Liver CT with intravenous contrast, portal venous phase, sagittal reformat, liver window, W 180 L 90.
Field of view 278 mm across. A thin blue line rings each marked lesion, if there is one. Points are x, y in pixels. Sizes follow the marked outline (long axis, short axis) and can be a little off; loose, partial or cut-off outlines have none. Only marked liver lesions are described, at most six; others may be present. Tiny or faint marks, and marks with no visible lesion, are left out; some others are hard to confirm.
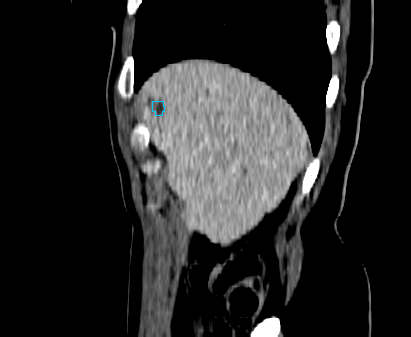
Description: There is an oval hypoattenuating lesion in the right lobe, toward the front, measuring about 1.0 x 0.7 cm. Its attenuation is about 40 HU; the adjacent liver is about 105 HU.
Impression: Oval hypoattenuating lesion, 1.0 cm, in the right lobe.